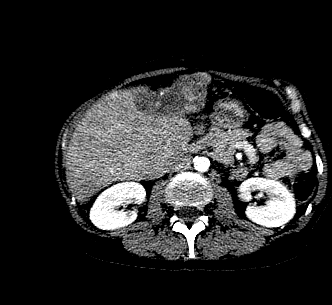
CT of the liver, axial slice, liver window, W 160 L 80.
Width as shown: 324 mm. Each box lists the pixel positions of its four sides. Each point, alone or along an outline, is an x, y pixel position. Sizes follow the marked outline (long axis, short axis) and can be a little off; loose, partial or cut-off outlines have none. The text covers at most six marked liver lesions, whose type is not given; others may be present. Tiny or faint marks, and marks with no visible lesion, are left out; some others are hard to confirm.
FINDINGS: Two focal liver lesions are marked on this slice. (1) Hypoattenuating mass lesion in the liver, at (158, 102). (2) Nearly isoattenuating lesion in the left hepatic lobe, at (192, 87). Lesion 1's attenuation is about 55 HU; the adjacent liver is about 85 HU.
Conclusion: Two liver lesions on this slice.